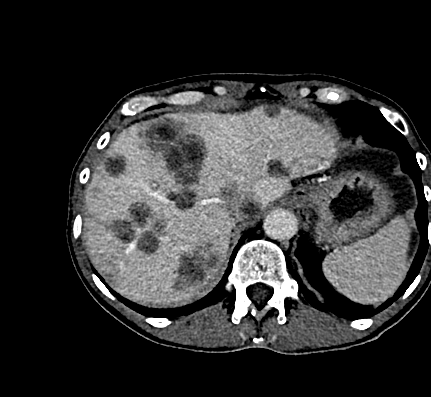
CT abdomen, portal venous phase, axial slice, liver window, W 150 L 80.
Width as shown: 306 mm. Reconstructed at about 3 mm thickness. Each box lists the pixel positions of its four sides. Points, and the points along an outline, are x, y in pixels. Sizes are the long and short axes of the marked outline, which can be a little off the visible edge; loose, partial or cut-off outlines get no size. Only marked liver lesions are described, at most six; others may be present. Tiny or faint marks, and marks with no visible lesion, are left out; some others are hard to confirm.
FINDINGS: Seven focal liver lesions are marked on this slice. (1) Lobulated poorly enhancing, hypoattenuating lesion in the liver, 67 x 38 mm overall, outline (165, 117) (182, 123) (187, 128) (196, 133) (204, 143) (205, 156) (199, 172) (198, 180) (193, 186) (195, 201) (192, 206) (185, 209) (178, 208) (168, 198) (167, 194) (174, 182) (166, 172) (162, 163) (152, 157) (149, 153) (141, 135) (143, 129) (150, 122). (2) Poorly enhancing, hypoattenuating lesion, in the right hepatic lobe, at (141, 217). This slice passes near its upper end. (3) Oval hypoattenuating, poorly enhancing lesion, 40 x 25 mm, mostly in the right hepatic lobe, outline (205, 242) (209, 242) (212, 245) (213, 250) (219, 257) (219, 266) (204, 282) (182, 289) (176, 288) (175, 282) (178, 276) (178, 267) (181, 256). (4) Lobulated hypoattenuating, poorly enhancing lesion, in the liver, at (249, 209). (5) 17 x 16 mm rounded poorly enhancing, hypoattenuating lesion in the right hepatic lobe, outline (111, 155) (120, 155) (125, 160) (124, 171) (116, 176) (108, 174) (104, 168) (105, 160). (6) Oval poorly enhancing, hypoattenuating focal lesion, 16 x 12 mm, in the liver, outline (271, 160) (280, 161) (287, 168) (287, 175) (271, 175) (267, 171) (267, 165). Lesion 1 measures about 50 HU against about 95 HU in the liver around it. It could be a cluster of lesions or two adjacent lesions that have merged.
Impression: Seven liver lesions in both lobes on this slice. All are hypoattenuating to the liver.